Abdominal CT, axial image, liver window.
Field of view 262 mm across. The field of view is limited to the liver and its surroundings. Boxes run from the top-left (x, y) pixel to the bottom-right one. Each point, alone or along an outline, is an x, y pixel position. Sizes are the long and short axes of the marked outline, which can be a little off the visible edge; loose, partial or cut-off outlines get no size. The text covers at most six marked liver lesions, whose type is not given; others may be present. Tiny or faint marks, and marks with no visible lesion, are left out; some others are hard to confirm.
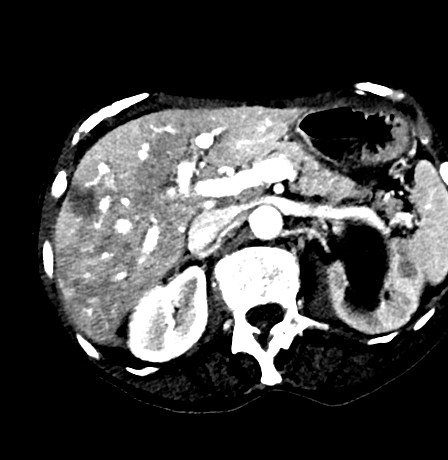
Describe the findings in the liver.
Round hypoattenuating lesion in the right lobe, about 2.1 x 1.8 cm.
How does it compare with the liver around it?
Its attenuation is about 80 HU; the adjacent liver is about 130 HU.
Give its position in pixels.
Its bounding box is (68, 187) to (99, 218).